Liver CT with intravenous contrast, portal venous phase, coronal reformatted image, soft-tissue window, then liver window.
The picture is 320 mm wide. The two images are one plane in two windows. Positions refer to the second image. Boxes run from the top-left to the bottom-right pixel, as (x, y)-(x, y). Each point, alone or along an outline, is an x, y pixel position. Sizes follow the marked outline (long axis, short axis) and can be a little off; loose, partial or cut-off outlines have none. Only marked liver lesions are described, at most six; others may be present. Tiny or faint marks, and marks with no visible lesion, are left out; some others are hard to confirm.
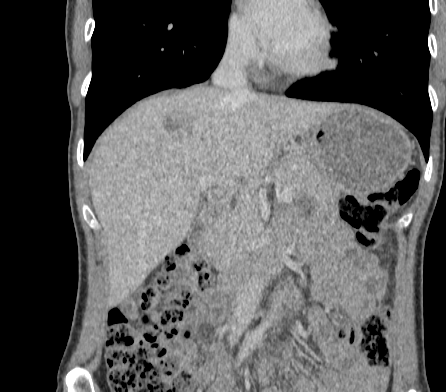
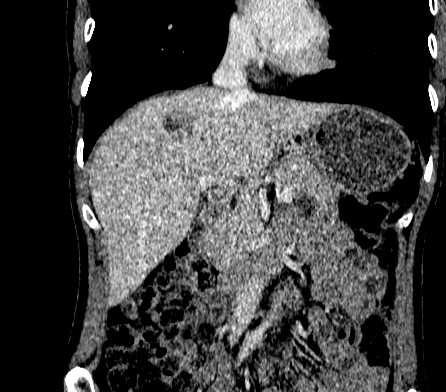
FINDINGS: This plane shows a hypoattenuating lesion in the liver. It measures about 75 HU against about 100 HU in the liver around it. It is partially enhancing, ranging from about 35 to 100 HU. Position: (179, 123).
Conclusion: Hypoattenuating lesion in the liver on this plane.